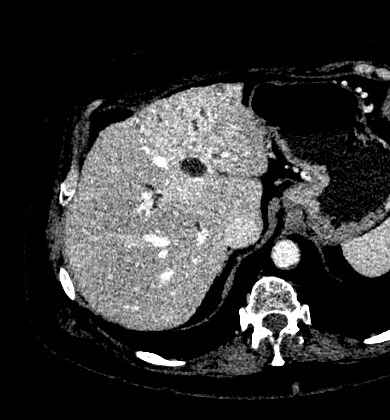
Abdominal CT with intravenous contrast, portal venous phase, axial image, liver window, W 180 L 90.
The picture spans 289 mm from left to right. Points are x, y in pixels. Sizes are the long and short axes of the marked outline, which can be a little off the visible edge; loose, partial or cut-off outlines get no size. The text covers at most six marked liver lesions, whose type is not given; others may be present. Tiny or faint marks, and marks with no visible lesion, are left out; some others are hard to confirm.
{"findings": "Oval hypoattenuating focal lesion in the liver, about 20 by 14 mm.", "appearance": "It measures about 25 HU against about 125 HU in the liver around it. It is well defined.", "impression": "Oval hypoattenuating focal lesion in the liver, up to 2.0 cm here."}